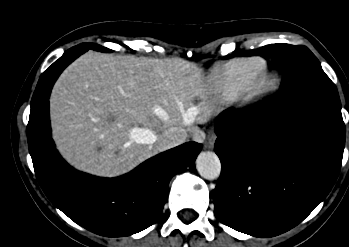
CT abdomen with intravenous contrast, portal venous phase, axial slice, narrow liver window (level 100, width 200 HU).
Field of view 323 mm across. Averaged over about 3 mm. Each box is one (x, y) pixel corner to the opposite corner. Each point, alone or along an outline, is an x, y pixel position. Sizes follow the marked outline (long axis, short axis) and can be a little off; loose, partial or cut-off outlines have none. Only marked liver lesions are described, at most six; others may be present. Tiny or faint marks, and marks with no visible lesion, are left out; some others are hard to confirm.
On this image: Four focal liver lesions are marked on this slice. (1) Faintly hypoattenuating focal lesion in the liver, at (157, 125). This slice passes near its upper end. (2) Hypoattenuating focal lesion, 9 mm, in the right hepatic lobe, within (106, 115) to (115, 122). (3) Hypoattenuating focal lesion, 7 mm, in the left lobe, within (193, 97) to (199, 103). (4) Hypoattenuating lesion in the right hepatic lobe, at (98, 149). It is larger on the slices below. At this size, lesions 2 and 3 are too small to characterize. Lesion 1 is hypoattenuating to the liver parenchyma by about 15 HU (100 versus 115 HU).
Impression: Multiple liver lesions in both lobes. All are hypoattenuating to the liver.